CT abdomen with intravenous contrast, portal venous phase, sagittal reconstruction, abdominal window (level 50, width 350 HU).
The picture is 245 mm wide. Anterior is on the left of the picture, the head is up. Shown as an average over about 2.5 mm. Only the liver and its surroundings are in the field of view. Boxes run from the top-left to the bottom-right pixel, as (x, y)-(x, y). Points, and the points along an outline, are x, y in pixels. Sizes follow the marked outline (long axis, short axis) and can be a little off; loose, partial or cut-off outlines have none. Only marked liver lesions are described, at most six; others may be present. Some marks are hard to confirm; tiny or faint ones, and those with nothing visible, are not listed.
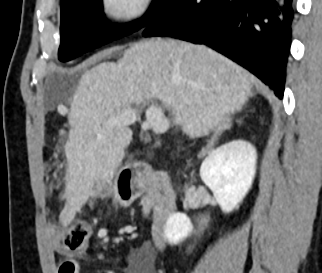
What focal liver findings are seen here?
This plane shows a hypoattenuating lesion in the liver, about 13 by 11 mm.
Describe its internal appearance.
Its attenuation is about 80 HU; the adjacent liver is about 110 HU.
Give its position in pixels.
Its bounding box is (92, 180)-(108, 193).